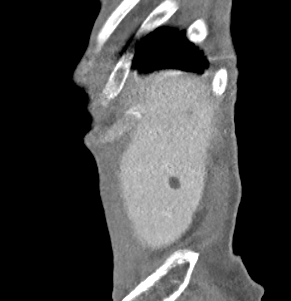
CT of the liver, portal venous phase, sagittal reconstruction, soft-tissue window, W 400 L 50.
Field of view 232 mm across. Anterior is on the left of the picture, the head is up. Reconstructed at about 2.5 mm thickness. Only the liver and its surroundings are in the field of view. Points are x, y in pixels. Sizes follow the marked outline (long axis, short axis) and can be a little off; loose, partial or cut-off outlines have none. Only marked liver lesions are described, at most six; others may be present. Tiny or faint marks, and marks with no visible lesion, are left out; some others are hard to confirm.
- Findings: A hypoattenuating lesion is seen in the right hepatic lobe; it measures about 12 x 10 mm on this plane.
- Appearance: Its attenuation is about 10 HU; the adjacent liver is about 125 HU. It is well defined.
- Position: It lies at (174, 183).
- Impression: Hypoattenuating lesion, 1.2 cm, in the right hepatic lobe.